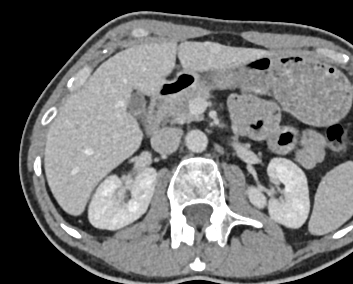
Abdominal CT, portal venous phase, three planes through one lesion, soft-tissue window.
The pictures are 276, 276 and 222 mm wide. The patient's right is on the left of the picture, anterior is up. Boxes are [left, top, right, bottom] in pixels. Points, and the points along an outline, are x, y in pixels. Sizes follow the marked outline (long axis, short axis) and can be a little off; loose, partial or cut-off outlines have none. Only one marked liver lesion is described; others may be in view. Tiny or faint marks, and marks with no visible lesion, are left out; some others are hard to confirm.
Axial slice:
An oval hyperattenuating lesion is seen in the left liver lobe; it measures about 14 by 8 mm on this slice. It measures about 135 HU against about 115 HU in the liver around it. Its outline runs through 206,42 212,42 217,44 220,50 219,53 215,54 211,52 205,46.
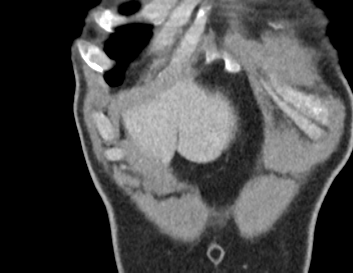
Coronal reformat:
Position: (212, 140).
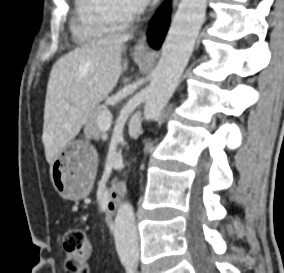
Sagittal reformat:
Location on the image: (48, 141).
Impression: Oval hyperattenuating lesion in the left liver lobe.